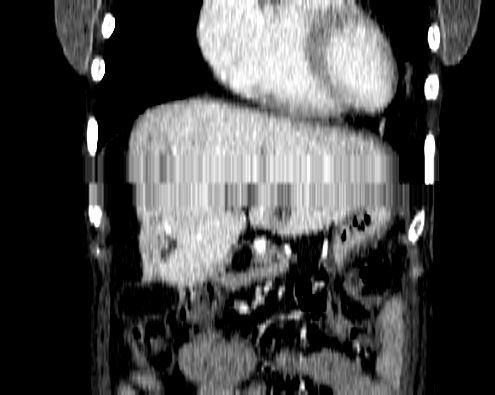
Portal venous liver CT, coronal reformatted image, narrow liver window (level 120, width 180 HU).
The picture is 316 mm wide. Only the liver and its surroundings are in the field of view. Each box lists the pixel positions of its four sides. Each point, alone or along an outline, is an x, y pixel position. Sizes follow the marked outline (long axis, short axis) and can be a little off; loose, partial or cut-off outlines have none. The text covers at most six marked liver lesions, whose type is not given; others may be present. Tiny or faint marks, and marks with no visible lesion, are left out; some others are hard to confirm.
FINDINGS: Two focal liver lesions are marked on this plane. (1) Hypoattenuating focal lesion in the liver, at (284, 197). (2) Hypoattenuating lesion in the liver, at (172, 246). Lesion 1 measures about 115 HU against about 175 HU in the liver around it. It is well defined.
Impression: Two liver lesions on this plane.